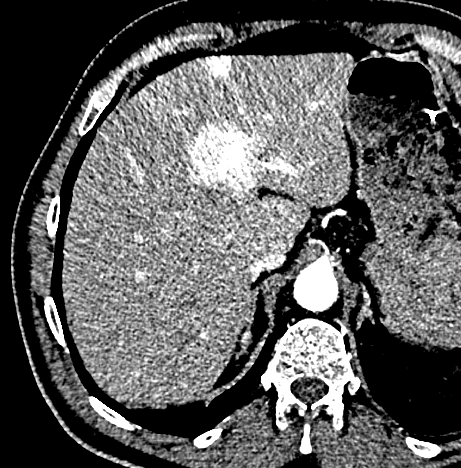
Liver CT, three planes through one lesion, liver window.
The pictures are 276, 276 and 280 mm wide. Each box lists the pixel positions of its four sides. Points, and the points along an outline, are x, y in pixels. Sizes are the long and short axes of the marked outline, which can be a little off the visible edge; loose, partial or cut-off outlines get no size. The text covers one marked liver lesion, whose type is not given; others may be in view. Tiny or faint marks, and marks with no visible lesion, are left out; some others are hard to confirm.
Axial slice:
There is a round hyperattenuating lesion in the left liver lobe, abutting the liver capsule, measuring about 1.5 x 1.3 cm. Position: left=208, top=56, right=230, bottom=76.
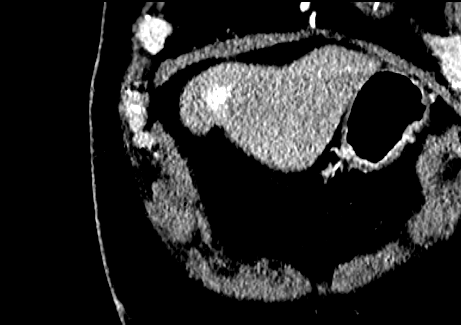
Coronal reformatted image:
2.0 x 1.3 cm. Position: left=207, top=85, right=230, bottom=113.
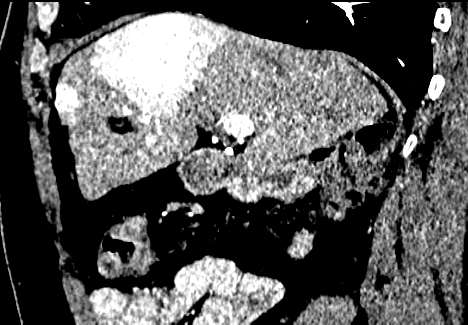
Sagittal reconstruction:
1.9 x 1.4 cm. Position: left=56, top=85, right=78, bottom=113.
Summary: The lesion is 1.7 x 1.5 x 1.7 cm in extent (transverse x anteroposterior x craniocaudal), about 1.8 mL.